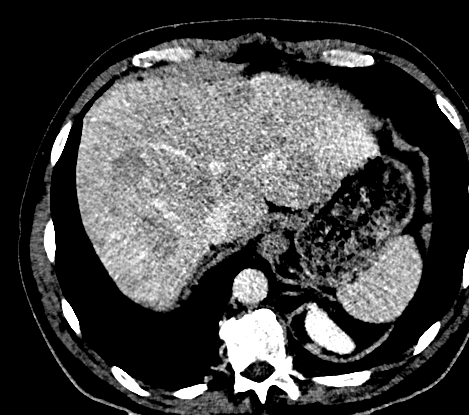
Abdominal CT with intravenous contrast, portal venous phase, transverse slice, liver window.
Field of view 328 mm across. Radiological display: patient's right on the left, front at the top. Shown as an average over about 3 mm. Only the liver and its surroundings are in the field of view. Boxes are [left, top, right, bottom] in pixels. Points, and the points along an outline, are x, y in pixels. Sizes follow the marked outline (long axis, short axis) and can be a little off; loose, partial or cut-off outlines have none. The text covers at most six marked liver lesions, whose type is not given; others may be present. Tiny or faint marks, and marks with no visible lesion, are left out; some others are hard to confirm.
This slice shows at least five marked liver lesions. (1) Hypoattenuating focal lesion, 27 x 25 mm, mostly in the right hepatic lobe, outline 126,150 135,151 143,159 146,165 145,175 136,184 133,185 119,185 115,182 112,176 111,163 113,159. (2) Hypoattenuating lesion mostly in the right hepatic lobe, at (166, 239). (3) 18 x 14 mm slightly hypoattenuating lesion in the left hepatic lobe, outline 240,83 247,84 251,89 251,94 248,101 240,105 234,105 230,100 230,94 233,88. (4) Hypoattenuating focal lesion in the liver, at (205, 182). This slice passes near its upper end. (5) Hypoattenuating focal lesion, 7 mm, in the left hepatic lobe, outline 276,137 283,138 284,143 281,145 278,144 276,142. Lesion 5 is too small to characterize. Lesion 1 is hypoattenuating to the liver parenchyma by about 20 HU (85 versus 105 HU).